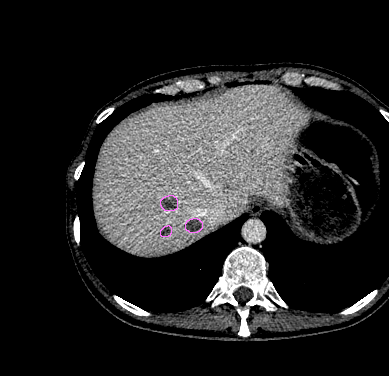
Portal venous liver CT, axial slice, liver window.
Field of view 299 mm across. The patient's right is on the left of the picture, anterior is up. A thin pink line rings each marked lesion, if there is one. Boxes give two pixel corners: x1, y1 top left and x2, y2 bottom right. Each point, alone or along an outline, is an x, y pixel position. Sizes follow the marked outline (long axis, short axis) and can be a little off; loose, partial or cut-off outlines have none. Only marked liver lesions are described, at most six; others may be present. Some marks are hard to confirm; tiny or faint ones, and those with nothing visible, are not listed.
Three focal liver lesions are marked on this slice. (1) 1.3 x 1.1 cm poorly enhancing, hypoattenuating focal lesion in the right hepatic lobe, at (169, 203). (2) 1.3 x 1.0 cm hypoattenuating, poorly enhancing lesion in the liver, at (194, 225). (3) 0.9 x 0.7 cm hypoattenuating focal lesion in the right hepatic lobe, at (166, 231). Lesion 1 is hypoattenuating to the liver parenchyma by about 60 HU (50 versus 110 HU).